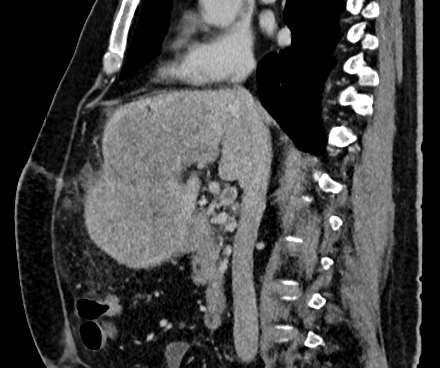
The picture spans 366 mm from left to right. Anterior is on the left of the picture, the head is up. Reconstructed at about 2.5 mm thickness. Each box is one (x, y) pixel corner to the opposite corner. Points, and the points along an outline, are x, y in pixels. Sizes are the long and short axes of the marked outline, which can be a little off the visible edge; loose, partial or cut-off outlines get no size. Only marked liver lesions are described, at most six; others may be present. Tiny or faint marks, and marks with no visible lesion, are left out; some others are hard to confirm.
CT of the upper abdomen with intravenous contrast, portal venous phase, sagittal reconstruction, abdominal window (level 60, width 360 HU).
FINDINGS: This plane shows a large lobulated hypoattenuating lesion mainly in the left lobe, subcapsular. Its attenuation is about 70 HU; the adjacent liver is about 90 HU. Its outline is notched, as when neighboring lesions touch. Position: (149, 143).
Conclusion: Large lobulated hypoattenuating lesion mainly in the left lobe.